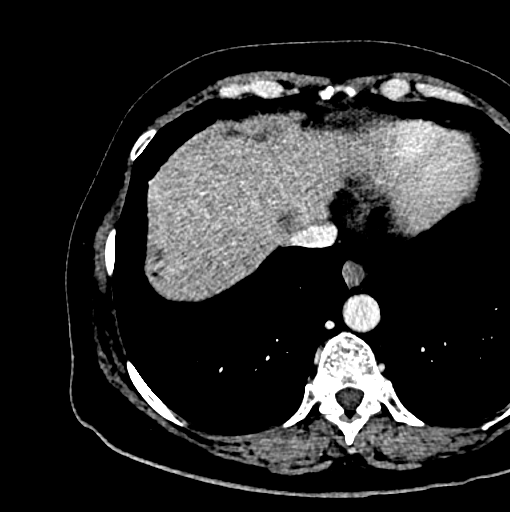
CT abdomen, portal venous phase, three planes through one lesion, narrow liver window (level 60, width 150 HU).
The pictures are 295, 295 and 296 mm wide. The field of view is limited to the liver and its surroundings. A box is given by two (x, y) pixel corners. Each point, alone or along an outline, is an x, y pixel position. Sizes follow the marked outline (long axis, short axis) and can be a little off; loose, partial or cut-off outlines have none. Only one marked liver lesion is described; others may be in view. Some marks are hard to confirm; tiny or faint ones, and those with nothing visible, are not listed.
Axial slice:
A hypoattenuating focal lesion is seen in the liver. Its attenuation is about 55 HU; the adjacent liver is about 80 HU. It lies at (289, 221).
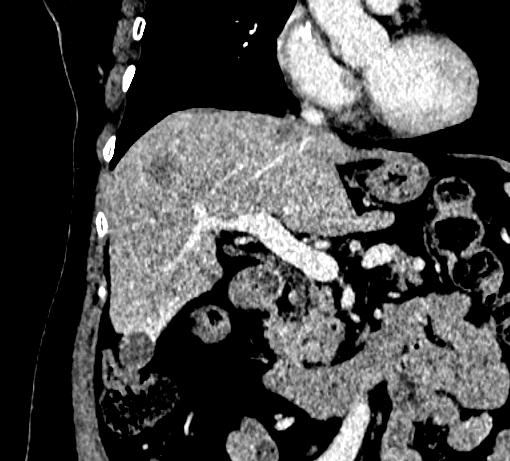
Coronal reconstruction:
1.7 x 1.4 cm. Its bounding box is (275, 121)-(302, 142).
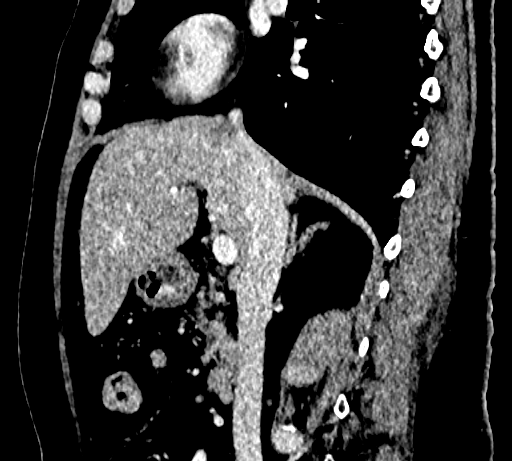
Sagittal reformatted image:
1.7 x 1.5 cm. Its bounding box is (207, 119)-(234, 144).
IMPRESSION: Hypoattenuating focal lesion in the liver.